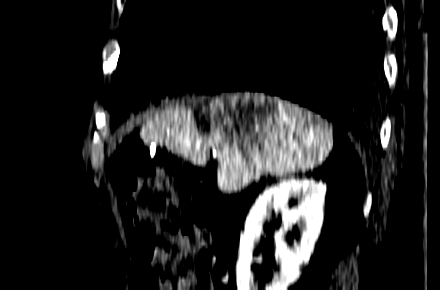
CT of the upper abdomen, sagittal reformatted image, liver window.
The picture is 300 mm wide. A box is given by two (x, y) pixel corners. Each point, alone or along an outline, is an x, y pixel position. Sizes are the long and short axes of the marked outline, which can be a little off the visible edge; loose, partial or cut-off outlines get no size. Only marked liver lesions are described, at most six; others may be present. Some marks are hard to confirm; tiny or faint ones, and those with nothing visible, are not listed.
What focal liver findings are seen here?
This plane shows a lobulated hypoattenuating mass lesion in the right lobe.
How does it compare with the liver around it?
Its attenuation is about 70 HU; the adjacent liver is about 125 HU. Its attenuation is heterogeneous, from about 40 to 105 HU. It may consist of adjoining lesions.
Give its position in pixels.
Location on the image: (245, 121).